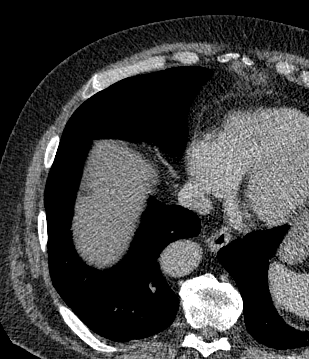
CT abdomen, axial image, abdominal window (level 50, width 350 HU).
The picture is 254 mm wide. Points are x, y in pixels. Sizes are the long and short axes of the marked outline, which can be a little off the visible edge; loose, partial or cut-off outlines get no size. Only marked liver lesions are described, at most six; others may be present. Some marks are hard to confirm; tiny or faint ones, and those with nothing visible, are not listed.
- Findings: There is a hypoattenuating lesion in the right liver lobe. This slice passes near its upper end.
- Appearance: It measures about 5 HU against about 55 HU in the liver around it.
- Position: (87, 192).
- Impression: Hypoattenuating lesion in the right liver lobe on this slice.